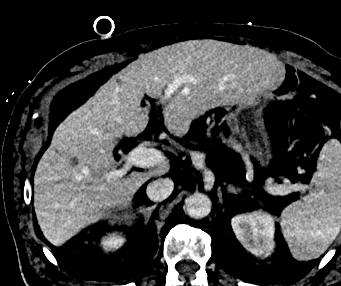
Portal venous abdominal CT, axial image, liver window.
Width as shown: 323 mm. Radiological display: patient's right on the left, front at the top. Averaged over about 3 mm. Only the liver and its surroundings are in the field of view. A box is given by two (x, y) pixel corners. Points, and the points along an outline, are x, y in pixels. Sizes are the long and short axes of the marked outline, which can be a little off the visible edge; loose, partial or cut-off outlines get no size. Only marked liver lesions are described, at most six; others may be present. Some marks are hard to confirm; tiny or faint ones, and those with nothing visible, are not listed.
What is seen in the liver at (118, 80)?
Hypoattenuating lesion in the liver, about 0.6 cm. It is too small to characterize.
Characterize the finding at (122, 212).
Hypoattenuating, poorly enhancing lesion in the right liver lobe, posteriorly. This slice passes near its lower end. Its attenuation is about 45 HU; the adjacent liver is about 85 HU.
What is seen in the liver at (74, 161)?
Hypoattenuating lesion in the right liver lobe, about 0.9 cm. It is too small to characterize.